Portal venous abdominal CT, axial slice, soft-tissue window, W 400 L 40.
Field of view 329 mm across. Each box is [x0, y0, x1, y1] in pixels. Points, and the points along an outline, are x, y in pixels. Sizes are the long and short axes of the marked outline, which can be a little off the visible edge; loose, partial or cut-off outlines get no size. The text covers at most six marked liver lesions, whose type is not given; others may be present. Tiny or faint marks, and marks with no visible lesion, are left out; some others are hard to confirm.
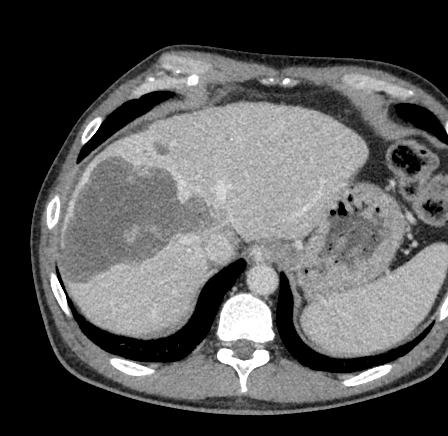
FINDINGS: Two focal liver lesions are marked on this slice. (1) 126 by 80 mm hypoattenuating mass mainly in the right lobe, outline 108,157 120,157 136,170 156,167 166,171 175,183 177,198 181,202 198,195 210,206 221,209 222,217 203,233 175,234 156,253 139,262 117,262 85,281 71,281 61,269 58,251 80,190 94,166. (2) Poorly enhancing, hypoattenuating lesion, 12 by 9 mm, in the liver, outline 156,142 165,144 168,149 167,152 164,154 158,153 154,147 154,144. Lesion 1's attenuation is about 30 HU; the adjacent liver is about 120 HU. It is well circumscribed.
IMPRESSION: Two liver lesions, the largest 12.6 cm on this slice.